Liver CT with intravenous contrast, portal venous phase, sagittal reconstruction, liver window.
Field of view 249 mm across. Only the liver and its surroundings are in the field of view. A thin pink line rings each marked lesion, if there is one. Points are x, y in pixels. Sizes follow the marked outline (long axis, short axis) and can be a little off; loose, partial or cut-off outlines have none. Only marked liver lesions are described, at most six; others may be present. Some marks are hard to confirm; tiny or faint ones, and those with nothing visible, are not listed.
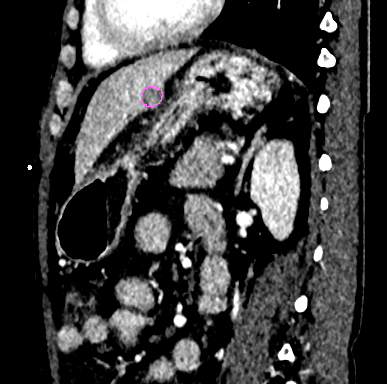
FINDINGS: Rounded hypoattenuating focal lesion in the left liver lobe, about 1.4 x 1.2 cm. It is hypoattenuating to the liver parenchyma by about 25 HU (105 versus 130 HU).
IMPRESSION: Rounded hypoattenuating focal lesion, 1.4 cm, in the left liver lobe.